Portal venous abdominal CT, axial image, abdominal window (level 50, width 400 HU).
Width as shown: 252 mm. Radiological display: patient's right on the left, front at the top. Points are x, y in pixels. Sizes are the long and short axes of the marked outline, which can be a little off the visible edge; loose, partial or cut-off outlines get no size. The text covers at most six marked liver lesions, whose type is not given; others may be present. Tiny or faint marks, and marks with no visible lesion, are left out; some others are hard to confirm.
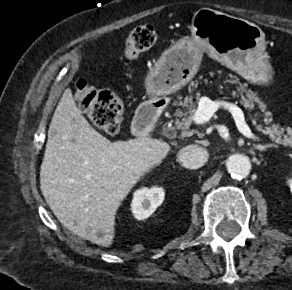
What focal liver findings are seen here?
Five focal liver lesions are marked on this slice. (1) Hypoattenuating lesion, in the right hepatic lobe, toward the back, at (90, 231). (2) 7 mm hypoattenuating focal lesion in the right liver lobe, at (53, 133). (3) Hypoattenuating lesion, in the right hepatic lobe, at (73, 121). This slice passes near its lower end. (4) 5 mm hypoattenuating lesion in the right lobe, at (72, 140). (5) 4 mm hypoattenuating lesion in the right hepatic lobe, toward the back, at (75, 222). Lesions 2, 4 and 5 are too small to characterize.
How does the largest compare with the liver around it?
Lesion 1 measures about 70 HU against about 100 HU in the liver around it.